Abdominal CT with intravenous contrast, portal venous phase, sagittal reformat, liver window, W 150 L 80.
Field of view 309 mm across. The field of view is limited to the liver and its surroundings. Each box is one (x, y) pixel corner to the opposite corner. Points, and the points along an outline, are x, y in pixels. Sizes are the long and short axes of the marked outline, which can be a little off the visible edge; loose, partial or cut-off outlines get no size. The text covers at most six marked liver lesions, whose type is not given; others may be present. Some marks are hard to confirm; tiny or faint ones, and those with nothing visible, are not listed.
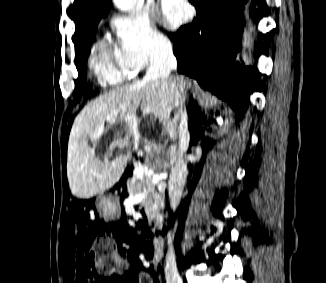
This plane shows two marked liver lesions. (1) Poorly enhancing, hypoattenuating lesion in the liver, at (118, 131). (2) 33 by 22 mm oval poorly enhancing, hypoattenuating mass lesion in the liver, within (139, 114) to (164, 145). Lesion 1 is hypoattenuating to the liver parenchyma by about 65 HU (50 versus 115 HU). It may consist of adjoining lesions. It is well defined.